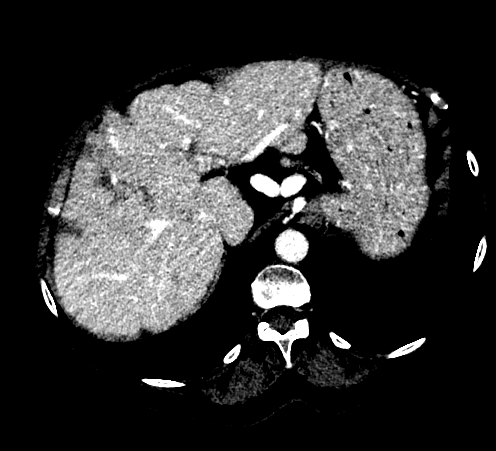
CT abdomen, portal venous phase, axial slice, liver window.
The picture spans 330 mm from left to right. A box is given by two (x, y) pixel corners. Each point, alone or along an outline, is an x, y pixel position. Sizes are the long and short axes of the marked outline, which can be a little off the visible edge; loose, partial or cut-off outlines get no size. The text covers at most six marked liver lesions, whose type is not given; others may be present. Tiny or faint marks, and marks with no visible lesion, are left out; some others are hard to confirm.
{"findings": "Hypoattenuating lesion in the right hepatic lobe. This slice passes near its lower end.", "position": "It lies at (76, 231).", "impression": "Hypoattenuating lesion in the right hepatic lobe."}